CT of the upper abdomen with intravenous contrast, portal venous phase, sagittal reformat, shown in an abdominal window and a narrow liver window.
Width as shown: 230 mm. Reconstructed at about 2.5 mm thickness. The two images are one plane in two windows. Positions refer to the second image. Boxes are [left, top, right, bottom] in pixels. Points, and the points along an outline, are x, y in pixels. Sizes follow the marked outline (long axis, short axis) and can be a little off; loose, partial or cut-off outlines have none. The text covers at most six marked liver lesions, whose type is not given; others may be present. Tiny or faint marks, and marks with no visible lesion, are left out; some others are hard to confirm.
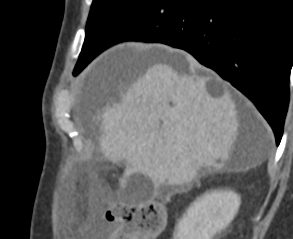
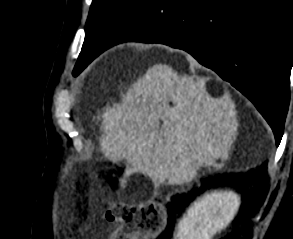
This plane shows at least three marked liver lesions. (1) Hypoattenuating focal lesion, 1.7 x 1.4 cm, in the right liver lobe, posteriorly, outline 210,79 219,80 223,84 223,93 220,97 213,97 207,92 206,82. (2) Hypoattenuating focal lesion, 0.5 cm, in the right lobe, posteriorly, outline 219,158 221,161 218,163 216,162 216,159. (3) Hypoattenuating lesion, 0.4 cm, in the right hepatic lobe, outline 169,102 172,102 173,105 169,105. At this size, lesions 2 and 3 are too small to characterize. Lesion 1 measures about 10 HU against about 90 HU in the liver around it. It is well defined.